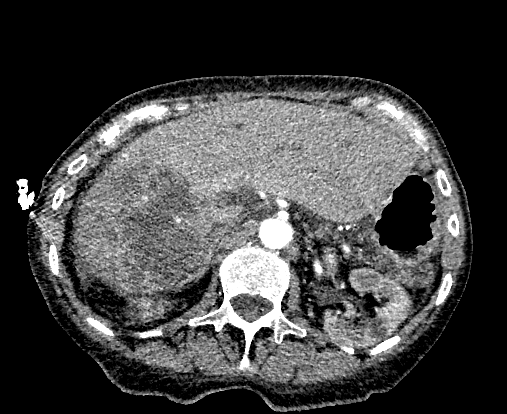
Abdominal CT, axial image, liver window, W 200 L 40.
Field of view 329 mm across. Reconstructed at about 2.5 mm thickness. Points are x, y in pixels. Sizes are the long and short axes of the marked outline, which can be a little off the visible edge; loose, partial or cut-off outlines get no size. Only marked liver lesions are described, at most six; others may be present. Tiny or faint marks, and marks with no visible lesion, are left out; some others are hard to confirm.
On this image: A mass lesion is seen mostly in the right hepatic lobe; it measures about 86 x 59 mm on this slice.
IMPRESSION: Mass lesion, 8.6 cm, mostly in the right hepatic lobe.